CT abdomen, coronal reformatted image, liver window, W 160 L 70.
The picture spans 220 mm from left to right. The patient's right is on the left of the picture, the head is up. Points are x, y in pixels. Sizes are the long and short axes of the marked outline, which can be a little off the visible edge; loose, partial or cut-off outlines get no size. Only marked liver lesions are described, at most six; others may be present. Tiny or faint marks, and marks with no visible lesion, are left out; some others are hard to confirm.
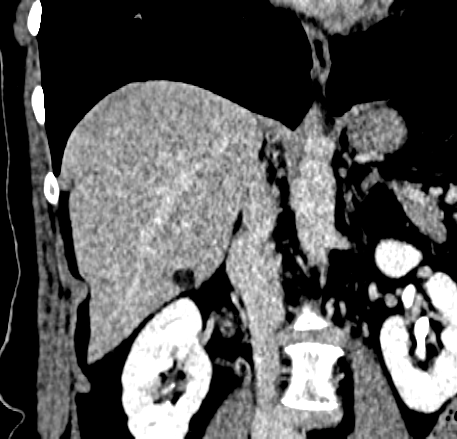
FINDINGS: This plane shows a hypoattenuating focal lesion in the right lobe, subcapsular, about 12 x 10 mm. It is hypoattenuating to the liver parenchyma by about 80 HU (5 versus 85 HU). Its margin is well defined. It lies at (184, 278).
Conclusion: Hypoattenuating focal lesion in the right lobe, 1.2 cm on this plane.